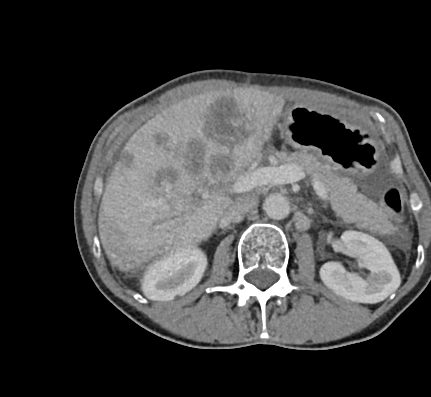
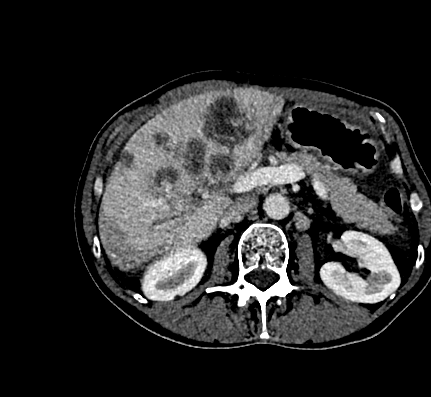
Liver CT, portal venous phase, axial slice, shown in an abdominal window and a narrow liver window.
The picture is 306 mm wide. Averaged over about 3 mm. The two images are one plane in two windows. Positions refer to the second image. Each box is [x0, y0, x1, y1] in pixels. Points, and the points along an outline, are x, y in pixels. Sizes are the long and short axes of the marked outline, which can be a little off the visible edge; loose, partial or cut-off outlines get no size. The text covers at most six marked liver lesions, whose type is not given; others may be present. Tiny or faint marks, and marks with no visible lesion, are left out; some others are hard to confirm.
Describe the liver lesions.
Two focal liver lesions are marked on this slice. (1) Large hypoattenuating mass lesion in the liver, at (225, 126). (2) 1.1 x 1.0 cm rounded hypoattenuating, poorly enhancing lesion in the right liver lobe, within [120, 153, 133, 167].
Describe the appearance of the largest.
Lesion 1's attenuation is about 50 HU; the adjacent liver is about 90 HU. It enhances only in part, measuring from about 30 to 85 HU. It could be a cluster of lesions or two adjacent lesions that have merged.